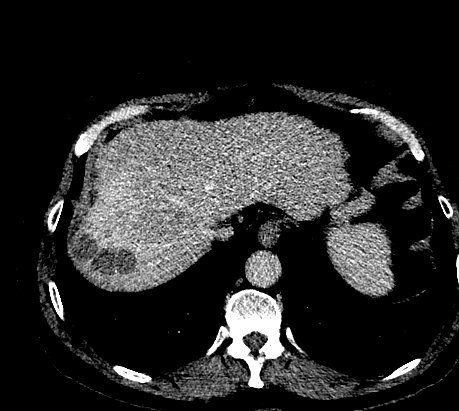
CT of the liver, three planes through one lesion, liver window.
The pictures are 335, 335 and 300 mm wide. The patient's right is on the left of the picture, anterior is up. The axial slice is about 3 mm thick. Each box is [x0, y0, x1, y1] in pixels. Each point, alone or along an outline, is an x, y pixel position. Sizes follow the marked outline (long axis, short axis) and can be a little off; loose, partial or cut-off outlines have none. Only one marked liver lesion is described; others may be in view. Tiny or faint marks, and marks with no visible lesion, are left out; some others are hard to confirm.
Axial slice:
This slice shows a hypoattenuating mass lesion in the right hepatic lobe, about 52 x 21 mm overall. Its attenuation is about 40 HU; the adjacent liver is about 85 HU. Its outline is notched, as when neighboring lesions touch. It lies within [69, 234, 135, 275].
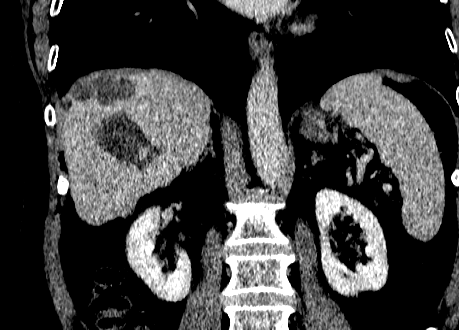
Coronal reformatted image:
46 x 24 mm. Position: [72, 73, 134, 104].
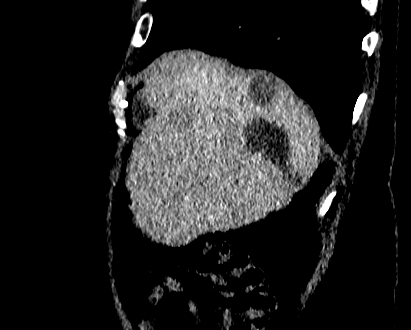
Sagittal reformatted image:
27 x 20 mm. It lies within [249, 71, 276, 106].
Impression: The lesion has a longest axial diameter of 52 mm over all slices, spans 26 mm from top to bottom and holds about 15 mL.